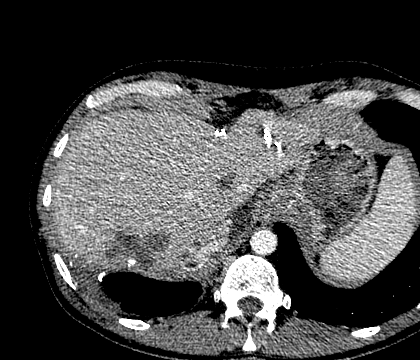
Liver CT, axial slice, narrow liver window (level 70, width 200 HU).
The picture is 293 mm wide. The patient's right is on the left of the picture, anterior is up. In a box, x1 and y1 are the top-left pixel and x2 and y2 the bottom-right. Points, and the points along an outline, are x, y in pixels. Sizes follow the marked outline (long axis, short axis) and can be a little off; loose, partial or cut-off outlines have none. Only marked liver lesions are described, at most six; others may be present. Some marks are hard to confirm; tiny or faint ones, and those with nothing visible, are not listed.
{"findings": "Two marked liver lesions are seen on this slice. (1) Lobulated hypoattenuating lesion, 46 x 26 mm overall, in the right liver lobe, posteriorly, outline 118,232 130,233 141,238 149,234 163,233 168,237 168,243 165,248 152,254 151,265 147,268 139,268 131,260 111,259 106,256 105,252 109,247 114,235. (2) 9 x 7 mm hypoattenuating focal lesion in the liver, outline 227,177 231,179 231,184 228,187 221,186 220,181.", "appearance": "Lesion 1 measures about 45 HU against about 85 HU in the liver around it. It could be a cluster of lesions or two adjacent lesions that have merged.", "impression": "Multiple liver lesions, up to 4.6 cm here."}